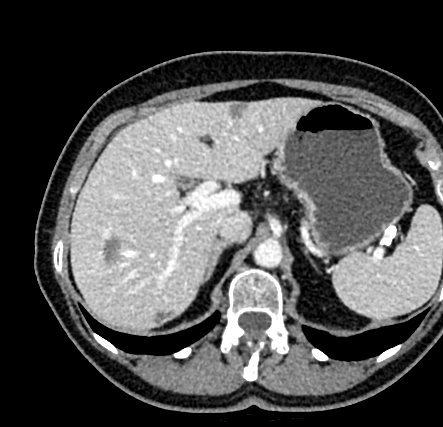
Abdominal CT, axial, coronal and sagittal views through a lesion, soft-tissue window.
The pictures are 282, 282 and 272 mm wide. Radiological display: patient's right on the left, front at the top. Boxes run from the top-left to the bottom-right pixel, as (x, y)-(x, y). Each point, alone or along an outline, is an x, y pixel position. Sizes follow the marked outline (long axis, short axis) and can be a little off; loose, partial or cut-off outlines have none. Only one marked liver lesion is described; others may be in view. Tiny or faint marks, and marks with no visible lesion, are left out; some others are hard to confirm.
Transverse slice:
An oval hypoattenuating lesion is seen in the right hepatic lobe; it measures about 18 x 11 mm on this slice. Its attenuation is about 60 HU; the adjacent liver is about 140 HU. It is well defined. Location on the image: (103, 237)-(120, 264).
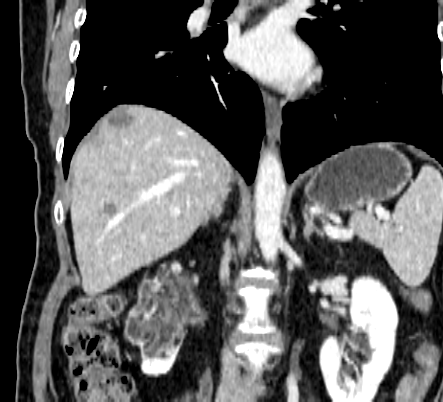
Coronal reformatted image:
Position: (110, 210).
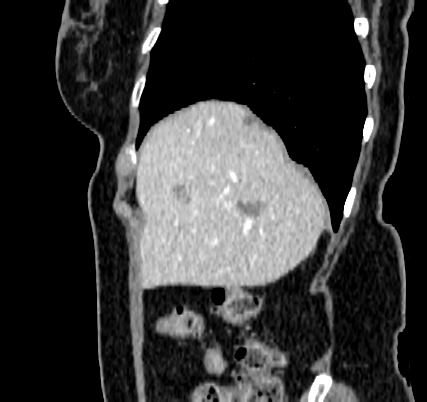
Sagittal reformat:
18 x 10 mm. Position: (237, 201)-(264, 219).
Impression: Oval hypoattenuating lesion in the right hepatic lobe.